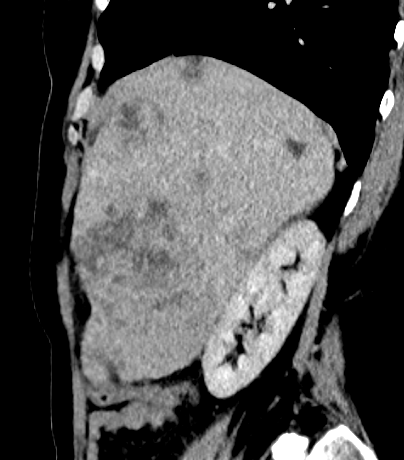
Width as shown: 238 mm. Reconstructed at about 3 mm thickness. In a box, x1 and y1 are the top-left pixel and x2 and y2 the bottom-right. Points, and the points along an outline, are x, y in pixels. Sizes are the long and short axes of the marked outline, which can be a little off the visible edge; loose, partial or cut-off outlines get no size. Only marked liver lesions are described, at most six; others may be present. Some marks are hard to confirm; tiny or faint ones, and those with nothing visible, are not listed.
CT abdomen, sagittal reformat, liver window, W 200 L 50.
This plane shows six marked areas, which belong to five liver lesions. (1a) Large hypoattenuating part mostly in the right hepatic lobe, at (142, 241). (1b) Hypoattenuating part, in the liver, at (135, 122). (2) Hypoattenuating focal lesion, 17 x 14 mm, in the right hepatic lobe, subcapsular, within x1=180 y1=56 x2=204 y2=82. (3) 12 x 10 mm round hypoattenuating lesion in the right lobe, within x1=193 y1=170 x2=210 y2=189. (4) Hypoattenuating lesion, 12 x 10 mm, in the right hepatic lobe, posteriorly, within x1=287 y1=139 x2=305 y2=157. (5) Hypoattenuating lesion, in the right liver lobe, at (246, 254). Part 1a is hypoattenuating to the liver parenchyma by about 20 HU (55 versus 75 HU). It could be a cluster of lesions or two adjacent lesions that have merged.